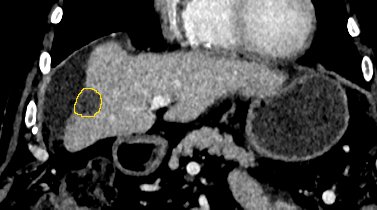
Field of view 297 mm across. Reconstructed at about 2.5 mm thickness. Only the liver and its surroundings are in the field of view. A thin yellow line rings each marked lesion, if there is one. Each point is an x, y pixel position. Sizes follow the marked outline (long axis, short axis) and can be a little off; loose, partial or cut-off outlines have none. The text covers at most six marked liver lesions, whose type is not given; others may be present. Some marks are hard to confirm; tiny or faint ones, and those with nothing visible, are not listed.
CT of the upper abdomen, portal venous phase, coronal reconstruction, liver window, W 180 L 80.
{"findings": "A rounded hypoattenuating lesion is seen mainly in the right lobe; it measures about 23 x 20 mm on this plane.", "appearance": "It is hypoattenuating to the liver parenchyma by about 60 HU (35 versus 95 HU). It is well circumscribed.", "impression": "Rounded hypoattenuating lesion, 2.3 cm, mainly in the right lobe."}